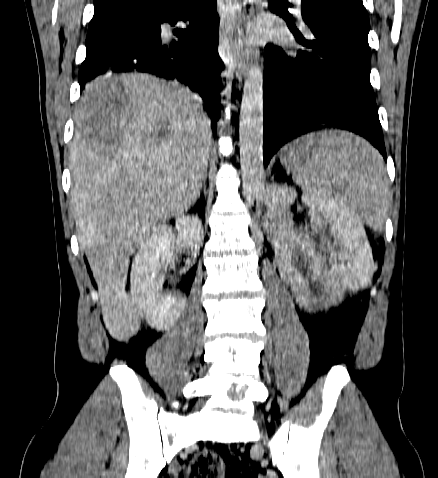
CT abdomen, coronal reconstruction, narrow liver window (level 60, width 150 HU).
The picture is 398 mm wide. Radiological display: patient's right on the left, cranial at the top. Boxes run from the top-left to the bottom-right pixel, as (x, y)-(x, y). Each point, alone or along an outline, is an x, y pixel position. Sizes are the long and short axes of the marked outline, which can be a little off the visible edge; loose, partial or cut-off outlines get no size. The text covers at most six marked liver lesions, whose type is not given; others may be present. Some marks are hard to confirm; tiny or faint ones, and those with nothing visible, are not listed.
This plane shows two marked liver lesions. (1) Large faintly hypoattenuating mass, in the right liver lobe, at (102, 117). (2) 20 by 12 mm ovoid hypoattenuating lesion in the right liver lobe, outline (164, 121) (167, 123) (167, 127) (169, 130) (169, 136) (166, 140) (163, 140) (162, 142) (158, 142) (156, 138) (156, 134). Lesion 1 measures about 60 HU against about 75 HU in the liver around it.